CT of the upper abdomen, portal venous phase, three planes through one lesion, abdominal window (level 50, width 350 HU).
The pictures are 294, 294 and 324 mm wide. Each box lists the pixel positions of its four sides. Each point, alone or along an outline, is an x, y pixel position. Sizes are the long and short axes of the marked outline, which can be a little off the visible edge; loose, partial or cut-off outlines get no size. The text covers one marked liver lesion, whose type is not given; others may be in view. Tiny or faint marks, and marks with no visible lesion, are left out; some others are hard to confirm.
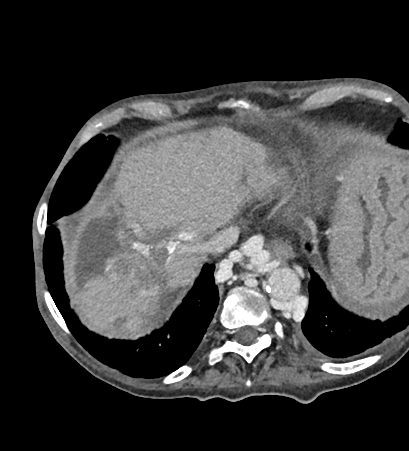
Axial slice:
A hypoattenuating lesion is seen in the right hepatic lobe. It measures about 65 HU against about 85 HU in the liver around it. Position: (143, 271).
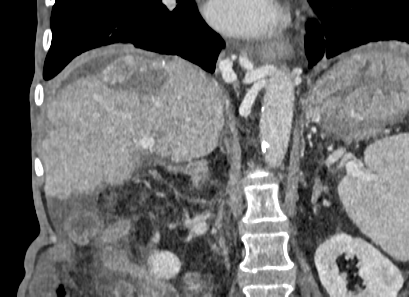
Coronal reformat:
It lies at (143, 74).
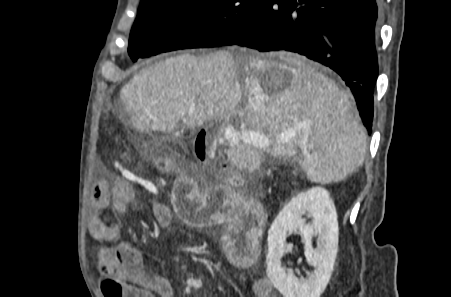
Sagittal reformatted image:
Location on the image: (272, 75).
Impression: Hypoattenuating lesion in the right hepatic lobe.